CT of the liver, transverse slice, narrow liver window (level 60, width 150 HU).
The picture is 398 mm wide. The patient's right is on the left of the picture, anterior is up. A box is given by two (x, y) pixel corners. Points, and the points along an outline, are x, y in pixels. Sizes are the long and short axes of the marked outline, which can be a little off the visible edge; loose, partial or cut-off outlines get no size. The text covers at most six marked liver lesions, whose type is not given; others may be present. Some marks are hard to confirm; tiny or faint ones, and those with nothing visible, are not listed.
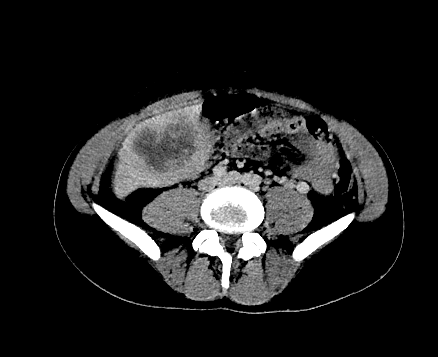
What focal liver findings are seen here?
An ovoid hypoattenuating lesion is seen mainly in the right lobe; it measures about 59 by 42 mm on this slice.
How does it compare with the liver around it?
It is hypoattenuating to the liver parenchyma by about 35 HU (40 versus 75 HU).
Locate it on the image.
Location on the image: (133, 121)-(195, 172).